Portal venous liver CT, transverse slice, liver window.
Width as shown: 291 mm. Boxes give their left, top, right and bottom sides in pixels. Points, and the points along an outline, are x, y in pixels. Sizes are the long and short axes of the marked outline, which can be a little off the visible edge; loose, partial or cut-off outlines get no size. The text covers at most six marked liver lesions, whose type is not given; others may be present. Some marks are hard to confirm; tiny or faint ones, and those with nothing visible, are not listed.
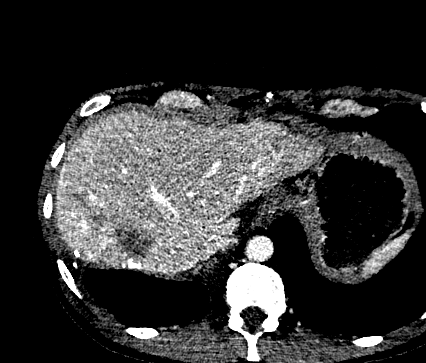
Findings: There is an ovoid hypoattenuating lesion in the right hepatic lobe, posteriorly, measuring about 2.8 x 1.9 cm. Its attenuation is about 70 HU; the adjacent liver is about 115 HU. Its edge follows (120, 228) (135, 230) (144, 235) (150, 241) (148, 252) (141, 259) (133, 261) (118, 247) (112, 235) (115, 230).
Summary: Ovoid hypoattenuating lesion, 2.8 cm, in the right hepatic lobe.